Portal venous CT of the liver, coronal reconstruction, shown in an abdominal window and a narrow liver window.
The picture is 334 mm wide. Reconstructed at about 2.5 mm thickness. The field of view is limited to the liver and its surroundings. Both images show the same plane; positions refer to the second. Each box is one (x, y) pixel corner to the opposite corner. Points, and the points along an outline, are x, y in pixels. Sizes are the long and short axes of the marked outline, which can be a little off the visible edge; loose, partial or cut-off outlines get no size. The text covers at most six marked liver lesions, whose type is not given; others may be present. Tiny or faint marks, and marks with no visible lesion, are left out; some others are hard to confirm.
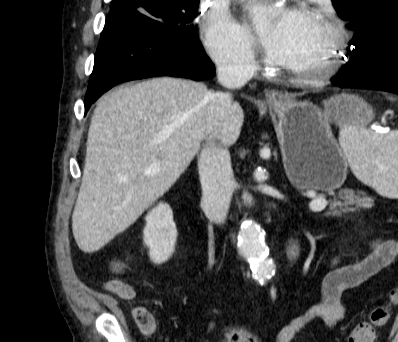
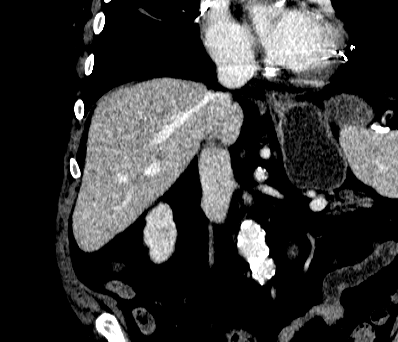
- Findings: This plane shows a poorly enhancing, hypoattenuating mass lesion in the left liver lobe, about 40 x 24 mm.
- Appearance: It is hypoattenuating to the liver parenchyma by about 60 HU (50 versus 110 HU).
- Position: (324, 95) to (370, 122).
- Impression: Poorly enhancing, hypoattenuating mass lesion in the left liver lobe, 4.0 cm on this plane.